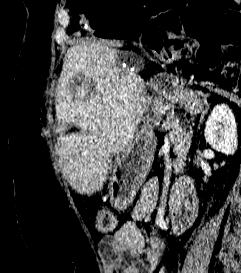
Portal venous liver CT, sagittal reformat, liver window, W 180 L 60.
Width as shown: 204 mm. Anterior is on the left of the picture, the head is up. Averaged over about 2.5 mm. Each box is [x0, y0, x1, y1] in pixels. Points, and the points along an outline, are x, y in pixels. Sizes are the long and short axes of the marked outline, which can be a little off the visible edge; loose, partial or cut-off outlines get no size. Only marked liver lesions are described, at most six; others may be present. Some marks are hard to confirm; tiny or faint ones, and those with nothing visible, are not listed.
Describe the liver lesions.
Hypoattenuating focal lesion in the liver, about 2.8 x 2.6 cm.
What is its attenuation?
It is hypoattenuating to the liver parenchyma by about 35 HU (60 versus 95 HU).
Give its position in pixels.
Its bounding box is [67, 71, 96, 102].